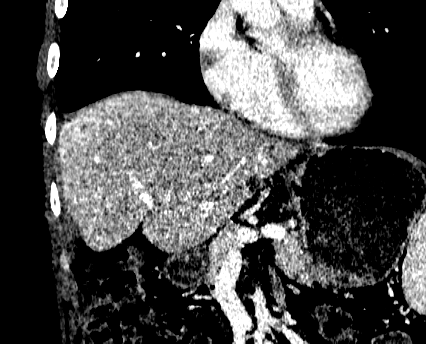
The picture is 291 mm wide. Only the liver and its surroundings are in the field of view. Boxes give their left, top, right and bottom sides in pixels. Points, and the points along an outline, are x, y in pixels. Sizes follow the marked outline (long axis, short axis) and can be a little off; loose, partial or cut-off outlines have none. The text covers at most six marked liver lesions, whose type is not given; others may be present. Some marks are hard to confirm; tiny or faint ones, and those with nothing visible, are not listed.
CT of the upper abdomen with intravenous contrast, portal venous phase, coronal reformat, narrow liver window (level 100, width 150 HU).
On this image: Round hypoattenuating lesion in the liver, about 10 by 10 mm. It is hypoattenuating to the liver parenchyma by about 75 HU (35 versus 110 HU). It is well defined. Its bounding box is left=246, top=176, right=260, bottom=189.
Impression: Round hypoattenuating lesion in the liver, 1.0 cm on this plane.